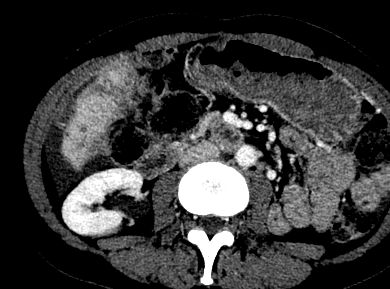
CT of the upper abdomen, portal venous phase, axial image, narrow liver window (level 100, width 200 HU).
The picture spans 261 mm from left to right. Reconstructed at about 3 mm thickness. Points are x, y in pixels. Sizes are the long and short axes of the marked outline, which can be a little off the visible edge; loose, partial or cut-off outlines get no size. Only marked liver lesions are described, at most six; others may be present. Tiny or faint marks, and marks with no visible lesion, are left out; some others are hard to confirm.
Two focal liver lesions are marked on this slice. (1) Hypoattenuating lesion in the right hepatic lobe, anteriorly, at (102, 88). (2) 0.4 cm hypoattenuating lesion in the right hepatic lobe, at (83, 128). At this size, lesion 2 is too small to characterize. Lesion 1's attenuation is about 80 HU; the adjacent liver is about 115 HU.